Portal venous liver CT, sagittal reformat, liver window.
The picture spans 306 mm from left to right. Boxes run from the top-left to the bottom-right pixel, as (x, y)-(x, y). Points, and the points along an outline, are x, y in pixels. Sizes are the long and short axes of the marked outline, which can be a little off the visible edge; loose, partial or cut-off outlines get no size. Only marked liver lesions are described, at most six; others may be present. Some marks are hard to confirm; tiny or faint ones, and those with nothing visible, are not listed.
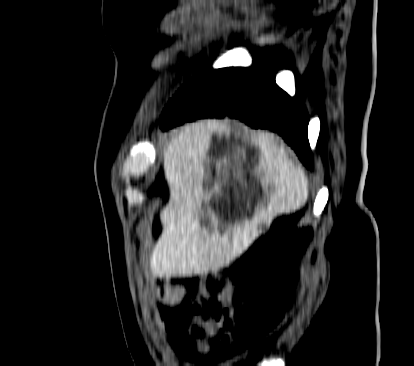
FINDINGS: A hypoattenuating, poorly enhancing lesion is seen in the right lobe; it measures about 79 x 54 mm on this plane. Its attenuation is about 40 HU; the adjacent liver is about 95 HU. Position: (199, 132)-(272, 236).
IMPRESSION: Hypoattenuating, poorly enhancing lesion in the right lobe, 7.9 cm on this plane.